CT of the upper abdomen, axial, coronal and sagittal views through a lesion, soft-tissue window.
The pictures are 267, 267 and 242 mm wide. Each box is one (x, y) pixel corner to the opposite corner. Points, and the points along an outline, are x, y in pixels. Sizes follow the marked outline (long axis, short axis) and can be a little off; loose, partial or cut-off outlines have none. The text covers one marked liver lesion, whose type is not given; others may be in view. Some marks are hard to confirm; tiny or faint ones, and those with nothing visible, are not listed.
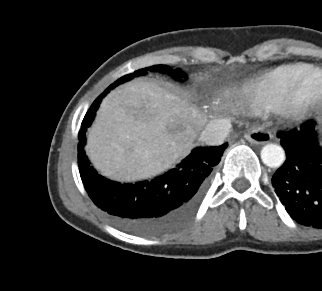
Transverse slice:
There is a hypoattenuating lesion mostly in the right hepatic lobe. It measures about 85 HU against about 105 HU in the liver around it. It lies at (182, 128).
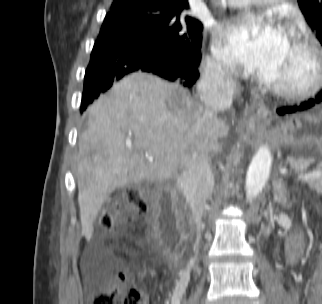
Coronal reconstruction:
32 by 22 mm. Position: (166, 87) to (201, 119).
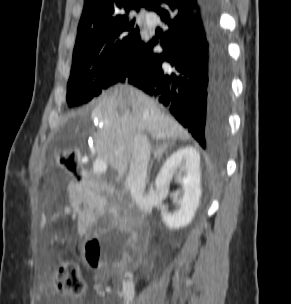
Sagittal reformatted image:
It lies at (127, 103).
IMPRESSION: Hypoattenuating lesion mostly in the right hepatic lobe.